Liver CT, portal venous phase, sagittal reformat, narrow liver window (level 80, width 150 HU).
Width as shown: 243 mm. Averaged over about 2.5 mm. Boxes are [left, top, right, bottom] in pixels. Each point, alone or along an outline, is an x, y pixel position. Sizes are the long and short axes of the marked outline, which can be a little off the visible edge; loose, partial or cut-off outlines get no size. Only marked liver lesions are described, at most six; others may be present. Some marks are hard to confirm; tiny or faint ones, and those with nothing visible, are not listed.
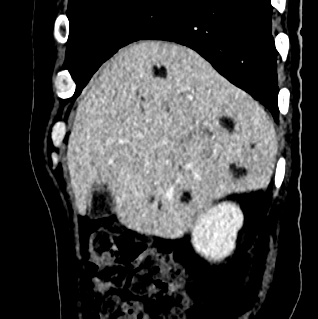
This plane shows five marked liver lesions. (1) Oval hypoattenuating focal lesion, 15 by 12 mm, in the right liver lobe, posteriorly, outline 231,163 246,167 247,173 243,178 237,179 233,177 229,169. (2) Ovoid hypoattenuating lesion, 14 by 10 mm, in the right lobe, posteriorly, outline 222,116 227,116 233,121 234,124 232,131 228,131 222,126 220,122. (3) 13 by 10 mm hypoattenuating focal lesion in the right liver lobe, outline 153,65 157,65 158,67 162,65 165,69 166,75 164,77 155,76 153,72. (4) 11 by 9 mm hypoattenuating lesion in the right hepatic lobe, outline 183,191 190,192 191,199 188,203 183,203 180,199. (5) 3 mm hypoattenuating lesion in the right lobe, posteriorly, outline 251,145 253,145 253,147 251,147. At this size, lesion 5 is too small to characterize. Lesion 1 measures about 25 HU against about 100 HU in the liver around it. It is well circumscribed.